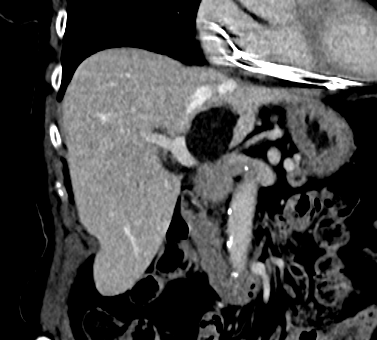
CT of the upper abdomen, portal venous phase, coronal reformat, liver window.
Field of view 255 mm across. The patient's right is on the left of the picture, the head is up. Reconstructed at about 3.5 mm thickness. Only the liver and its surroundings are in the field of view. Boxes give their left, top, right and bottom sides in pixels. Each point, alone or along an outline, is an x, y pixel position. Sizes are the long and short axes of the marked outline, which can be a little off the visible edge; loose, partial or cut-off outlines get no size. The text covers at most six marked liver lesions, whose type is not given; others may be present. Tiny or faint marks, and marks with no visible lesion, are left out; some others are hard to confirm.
- Findings: An oval hypoattenuating lesion is seen in the liver; it measures about 40 by 30 mm on this plane.
- Appearance: It is hypoattenuating to the liver parenchyma by about 100 HU (15 versus 115 HU). It is well defined.
- Position: Its edge follows (218, 105) (227, 105) (231, 108) (236, 115) (236, 120) (232, 129) (230, 141) (219, 156) (215, 157) (214, 159) (204, 159) (190, 150) (187, 141) (188, 135) (195, 115) (206, 110) (207, 108) (217, 107).
- Impression: Oval hypoattenuating lesion in the liver, 4.0 cm on this plane.